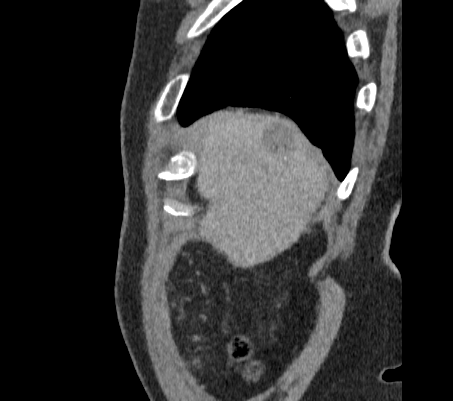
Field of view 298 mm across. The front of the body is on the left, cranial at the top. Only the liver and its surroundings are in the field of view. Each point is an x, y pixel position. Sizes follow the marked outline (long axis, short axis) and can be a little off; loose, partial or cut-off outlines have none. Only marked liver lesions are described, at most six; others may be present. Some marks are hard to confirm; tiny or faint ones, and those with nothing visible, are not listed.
Liver CT, sagittal reconstruction, soft-tissue window, W 400 L 50.
Findings: A round hypoattenuating focal lesion is seen in the right hepatic lobe; it measures about 23 by 22 mm on this plane. It is hypoattenuating to the liver parenchyma by about 30 HU (55 versus 85 HU).
IMPRESSION: Round hypoattenuating focal lesion in the right hepatic lobe, up to 2.3 cm here.